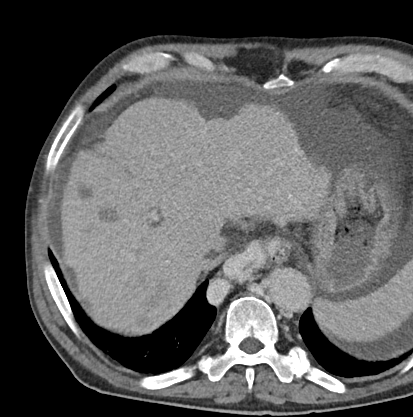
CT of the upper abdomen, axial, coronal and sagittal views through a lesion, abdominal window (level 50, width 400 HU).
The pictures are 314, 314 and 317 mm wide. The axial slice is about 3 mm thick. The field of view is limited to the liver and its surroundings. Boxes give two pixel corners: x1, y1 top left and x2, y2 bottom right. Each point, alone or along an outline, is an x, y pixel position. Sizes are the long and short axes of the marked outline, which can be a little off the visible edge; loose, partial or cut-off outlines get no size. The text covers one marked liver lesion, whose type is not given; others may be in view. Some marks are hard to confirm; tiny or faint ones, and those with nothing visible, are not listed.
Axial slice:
This slice shows a hypoattenuating lesion in the right lobe, about 16 by 12 mm. Its attenuation is about 50 HU; the adjacent liver is about 90 HU. It lies within x1=98 y1=207 x2=118 y2=222.
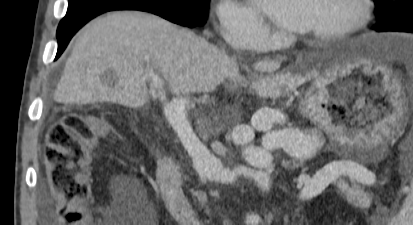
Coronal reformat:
16 by 14 mm. Position: x1=99 y1=68 x2=118 y2=87.
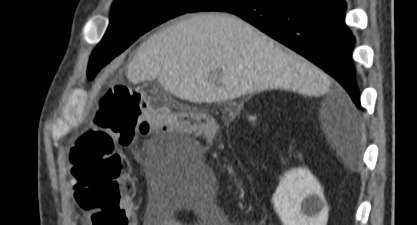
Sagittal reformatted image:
16 by 13 mm. Position: x1=207 y1=68 x2=223 y2=87.
Impression: The lesion is 1.6 x 1.3 x 1.5 cm in extent (transverse x anteroposterior x craniocaudal), about 1.5 mL.